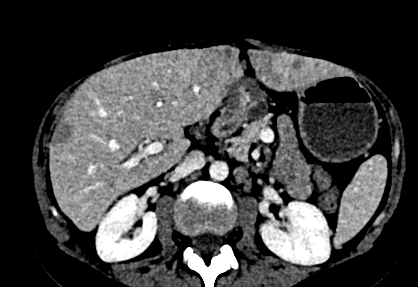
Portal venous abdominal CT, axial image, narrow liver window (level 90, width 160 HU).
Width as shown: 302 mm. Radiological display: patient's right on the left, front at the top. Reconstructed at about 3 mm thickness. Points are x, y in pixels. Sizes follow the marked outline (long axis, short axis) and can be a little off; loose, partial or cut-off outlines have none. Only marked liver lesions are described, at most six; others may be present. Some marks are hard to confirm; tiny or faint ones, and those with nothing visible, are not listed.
This slice shows four marked liver lesions. (1) Lesion with heterogeneous contrast enhancement, in the left hepatic lobe, subcapsular, at (219, 58). (2) 16 x 14 mm rounded hypoattenuating lesion in the right hepatic lobe, at (63, 132). (3) 8 x 6 mm hypoattenuating lesion in the left hepatic lobe, at (297, 63). (4) 4 mm hypoattenuating lesion in the right hepatic lobe, at (111, 184). At this size, lesions 3 and 4 are too small to characterize.